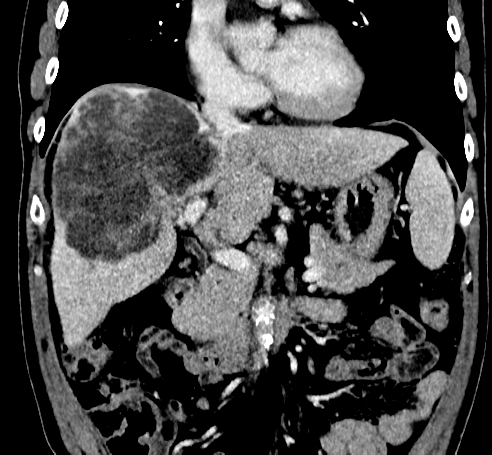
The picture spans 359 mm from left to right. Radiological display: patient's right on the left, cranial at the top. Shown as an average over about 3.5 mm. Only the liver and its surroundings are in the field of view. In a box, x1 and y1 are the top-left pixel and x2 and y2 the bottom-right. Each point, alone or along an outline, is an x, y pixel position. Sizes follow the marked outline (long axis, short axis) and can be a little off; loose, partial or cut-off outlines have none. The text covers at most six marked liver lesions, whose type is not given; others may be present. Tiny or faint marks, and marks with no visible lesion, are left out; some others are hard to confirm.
CT of the upper abdomen, portal venous phase, coronal reconstruction, narrow liver window (level 70, width 150 HU).
- Findings: There is a hypoattenuating, poorly enhancing mass in the right liver lobe, subcapsular, measuring about 13.6 x 10.7 cm.
- Appearance: It measures about 40 HU against about 90 HU in the liver around it.
- Position: It lies within x1=54 y1=86 x2=216 y2=262.
- Impression: Hypoattenuating, poorly enhancing mass in the right liver lobe, 13.6 cm on this plane.